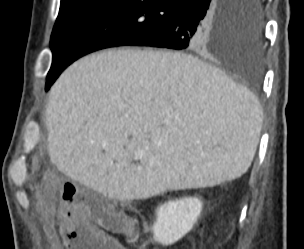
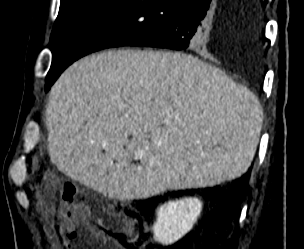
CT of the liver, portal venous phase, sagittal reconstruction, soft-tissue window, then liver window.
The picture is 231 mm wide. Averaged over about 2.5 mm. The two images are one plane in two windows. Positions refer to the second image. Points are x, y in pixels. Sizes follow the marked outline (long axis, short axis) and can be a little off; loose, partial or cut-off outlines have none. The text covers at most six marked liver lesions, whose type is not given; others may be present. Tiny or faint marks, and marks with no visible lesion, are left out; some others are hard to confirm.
Findings: No focal liver lesion is marked on this plane. Liver attenuation is about 105 HU.